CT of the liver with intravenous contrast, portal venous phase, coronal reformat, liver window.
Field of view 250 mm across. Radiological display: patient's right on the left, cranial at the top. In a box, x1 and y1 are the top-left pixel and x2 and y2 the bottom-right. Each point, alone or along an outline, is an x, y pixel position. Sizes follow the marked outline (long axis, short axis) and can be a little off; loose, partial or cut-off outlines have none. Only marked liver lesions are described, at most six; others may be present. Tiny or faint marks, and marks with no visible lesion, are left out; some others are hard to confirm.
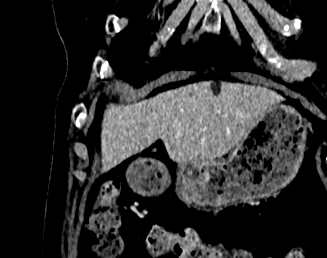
Description: Two focal liver lesions are marked on this plane. (1) 1.2 x 0.9 cm hypoattenuating lesion in the left hepatic lobe, abutting the liver capsule, within x1=211 y1=80 x2=221 y2=95. (2) Hypoattenuating lesion, 0.3 cm, in the left liver lobe, within x1=190 y1=92 x2=193 y2=95. Lesion 2 is too small to characterize. Lesion 1's attenuation is about 15 HU; the adjacent liver is about 110 HU. It is well circumscribed.
Summary: Two liver lesions in the left lobe, the largest 1.2 cm on this plane.